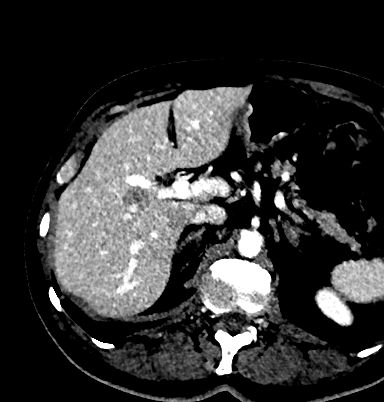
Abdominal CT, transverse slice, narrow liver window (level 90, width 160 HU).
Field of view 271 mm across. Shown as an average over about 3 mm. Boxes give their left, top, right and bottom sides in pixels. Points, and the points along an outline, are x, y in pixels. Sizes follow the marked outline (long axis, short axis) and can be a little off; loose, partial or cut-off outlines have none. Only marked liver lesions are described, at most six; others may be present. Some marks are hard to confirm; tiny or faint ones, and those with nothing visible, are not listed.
FINDINGS: This slice shows two marked liver lesions. (1) 1.9 x 1.5 cm hypoattenuating focal lesion in the right lobe, within left=123, top=186, right=149, bottom=208. (2) Round mildly hypoattenuating lesion in the liver, at (177, 218). This slice passes near its upper end. Lesion 1 is hypoattenuating to the liver parenchyma by about 30 HU (85 versus 115 HU).
Impression: Multiple liver lesions, up to 1.9 cm here.